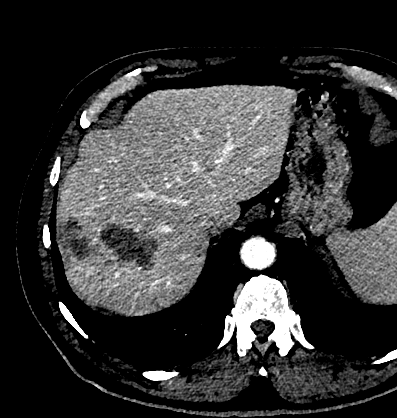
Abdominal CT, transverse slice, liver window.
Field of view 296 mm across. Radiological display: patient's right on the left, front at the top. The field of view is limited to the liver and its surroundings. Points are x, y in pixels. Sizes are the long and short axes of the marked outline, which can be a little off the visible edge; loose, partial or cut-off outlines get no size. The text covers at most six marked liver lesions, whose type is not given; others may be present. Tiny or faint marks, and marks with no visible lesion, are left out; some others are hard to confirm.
Description: Two marked liver lesions are seen on this slice. (1) Hypoattenuating lesion, 46 by 29 mm, in the right hepatic lobe, at (128, 246). (2) Hypoattenuating mass in the right hepatic lobe, at (79, 247). This slice passes near its upper end. Lesion 1 is hypoattenuating to the liver parenchyma by about 50 HU (45 versus 95 HU).
IMPRESSION: Two liver lesions in the right lobe, the largest 4.6 cm on this slice.